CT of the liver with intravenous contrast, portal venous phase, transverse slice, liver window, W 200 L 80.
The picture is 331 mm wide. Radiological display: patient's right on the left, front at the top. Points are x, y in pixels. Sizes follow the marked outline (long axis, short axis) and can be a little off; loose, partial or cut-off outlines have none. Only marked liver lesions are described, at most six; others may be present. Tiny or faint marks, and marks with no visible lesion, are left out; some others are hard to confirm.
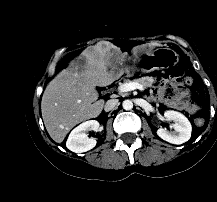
- Findings: One marked liver lesion appears as three separate parts on this slice. (1a) Large lobulated hypoattenuating part, mainly in the left lobe, at (116, 64). (1b) Hypoattenuating part mainly in the right lobe, at (78, 66). (1c) 7 mm hypoattenuating part in the left lobe, at (103, 45).
- Appearance: Part 1a is hypoattenuating to the liver parenchyma by about 35 HU (60 versus 95 HU). It may consist of adjoining lesions.